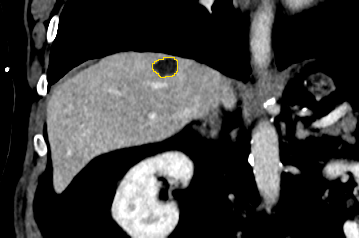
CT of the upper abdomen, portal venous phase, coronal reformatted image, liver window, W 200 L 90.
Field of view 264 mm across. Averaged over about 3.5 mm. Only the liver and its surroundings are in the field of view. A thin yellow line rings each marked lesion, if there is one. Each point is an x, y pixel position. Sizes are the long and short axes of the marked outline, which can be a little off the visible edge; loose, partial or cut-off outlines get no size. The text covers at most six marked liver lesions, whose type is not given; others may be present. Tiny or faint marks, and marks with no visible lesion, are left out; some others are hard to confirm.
FINDINGS: An ovoid hypoattenuating lesion is seen in the right liver lobe; it measures about 18 x 14 mm on this plane. It measures about 10 HU against about 110 HU in the liver around it. It is well defined.
Impression: Ovoid hypoattenuating lesion in the right liver lobe, 1.8 cm on this plane.